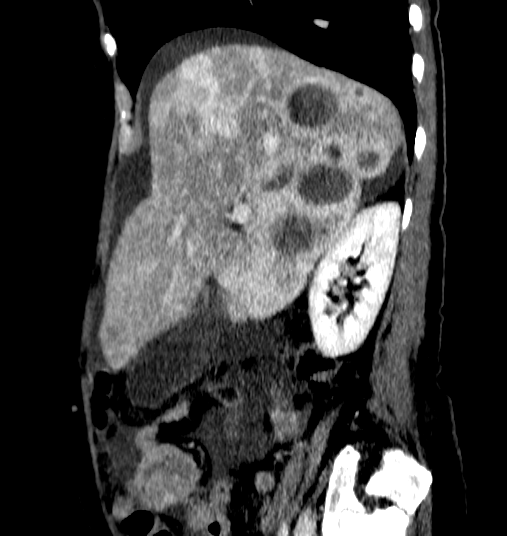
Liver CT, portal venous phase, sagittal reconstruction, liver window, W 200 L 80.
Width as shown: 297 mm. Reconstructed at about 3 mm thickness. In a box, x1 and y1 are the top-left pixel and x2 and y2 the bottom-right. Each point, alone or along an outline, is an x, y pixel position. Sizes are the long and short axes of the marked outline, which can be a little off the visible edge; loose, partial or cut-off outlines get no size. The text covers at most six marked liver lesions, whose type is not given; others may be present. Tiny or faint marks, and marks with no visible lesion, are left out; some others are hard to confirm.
{"findings": "There are at least 11 marked areas on this plane; they are parts of at least ten liver lesions. (1) Lobulated hypoattenuating mass lesion in the right liver lobe, at (292, 235). (2) Lobulated poorly enhancing, hypoattenuating lesion in the right liver lobe, 38 x 31 mm overall, within x1=297 y1=145 x2=352 y2=206. (3) Rounded hypoattenuating lesion, 29 x 26 mm, in the right lobe, within x1=287 y1=84 x2=336 y2=127. (4) Mildly hypoattenuating lesion in the liver, at (227, 63). (5a) Hypoattenuating part in the liver, at (179, 123). (6) Hypoattenuating focal lesion in the right lobe, at (285, 166).", "appearance": "Lesion 1's attenuation is about 55 HU; the adjacent liver is about 115 HU. It is partially enhancing, ranging from about 30 to 100 HU. It could be a cluster of lesions or two adjacent lesions that have merged.", "impression": "Multiple liver lesions. All are hypoattenuating to the liver."}